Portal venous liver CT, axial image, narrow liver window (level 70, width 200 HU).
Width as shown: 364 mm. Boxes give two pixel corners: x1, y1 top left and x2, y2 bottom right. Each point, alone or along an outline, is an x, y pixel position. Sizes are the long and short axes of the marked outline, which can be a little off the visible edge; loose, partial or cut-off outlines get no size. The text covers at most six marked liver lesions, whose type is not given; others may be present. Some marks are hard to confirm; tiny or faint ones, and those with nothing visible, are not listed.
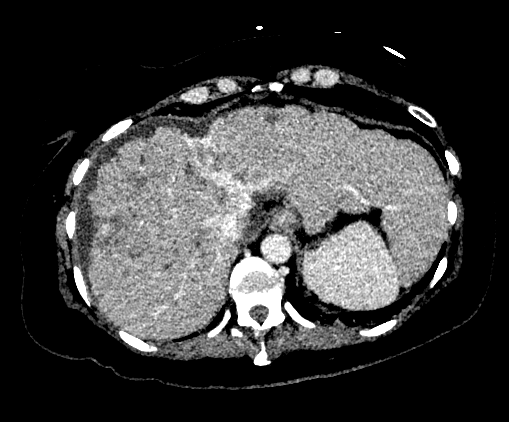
This slice shows three marked liver lesions. (1) Rounded hypoattenuating, poorly enhancing lesion, 11 x 10 mm, in the left hepatic lobe, within x1=265 y1=110 x2=279 y2=124. (2) 6 mm hypoattenuating lesion in the right lobe, within x1=139 y1=156 x2=146 y2=164. (3) Hypoattenuating focal lesion in the right liver lobe, at (105, 242). This slice passes near its lower end. Lesion 1 measures about 45 HU against about 95 HU in the liver around it.